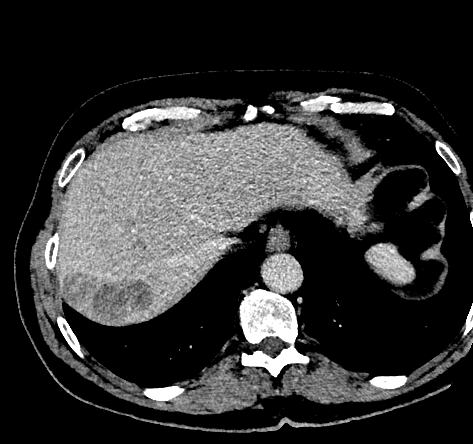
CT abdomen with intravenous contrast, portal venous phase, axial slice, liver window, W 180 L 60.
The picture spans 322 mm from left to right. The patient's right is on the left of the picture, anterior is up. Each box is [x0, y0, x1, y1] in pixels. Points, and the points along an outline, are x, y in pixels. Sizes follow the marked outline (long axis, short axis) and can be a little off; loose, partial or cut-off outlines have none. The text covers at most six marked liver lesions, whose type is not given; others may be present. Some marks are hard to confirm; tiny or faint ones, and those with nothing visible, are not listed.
Findings: This slice shows a lobulated hypoattenuating mass in the right hepatic lobe, about 62 x 26 mm overall. It measures about 55 HU against about 85 HU in the liver around it. It may consist of adjoining lesions. Its outline runs through 75,273 88,276 99,286 103,284 119,284 142,281 149,286 152,296 151,302 147,308 143,310 131,310 118,319 102,319 93,312 91,303 89,301 74,303 65,297 63,293 63,281 68,275.
IMPRESSION: Lobulated hypoattenuating mass in the right hepatic lobe, 6.2 cm on this slice.